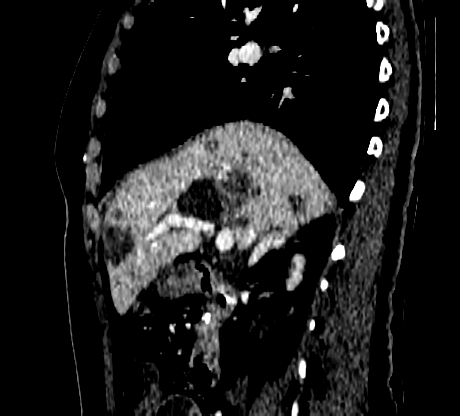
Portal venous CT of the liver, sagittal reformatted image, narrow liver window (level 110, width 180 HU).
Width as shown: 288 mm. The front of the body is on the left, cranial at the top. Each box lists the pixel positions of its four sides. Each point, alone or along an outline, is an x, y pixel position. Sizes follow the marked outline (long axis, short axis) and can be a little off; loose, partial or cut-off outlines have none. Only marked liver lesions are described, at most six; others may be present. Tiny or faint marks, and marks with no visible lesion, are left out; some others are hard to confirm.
{"findings": "There are four marked areas on this plane; they are parts of three liver lesions. (1a) Lobulated hypoattenuating part in the liver, 52 x 37 mm overall, within left=177, top=170, right=259, bottom=226. (2) Lobulated hypoattenuating, poorly enhancing lesion, 35 x 21 mm overall, in the liver, subcapsular, within left=103, top=211, right=135, bottom=265. (3) 13 x 9 mm oval hypoattenuating lesion in the liver, within left=289, top=195, right=305, bottom=213. (1b) 9 x 7 mm hypoattenuating part in the liver, within left=205, top=141, right=217, bottom=153.", "appearance": "Part 1a is hypoattenuating to the liver parenchyma by about 80 HU (45 versus 125 HU). It is partially enhancing. It could be a cluster of lesions or two adjacent lesions that have merged.", "impression": "Multiple liver lesions, up to 5.2 cm here. All are hypoattenuating to the liver."}